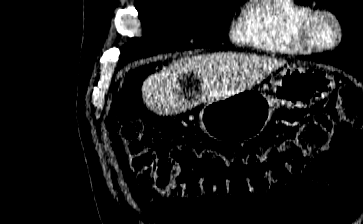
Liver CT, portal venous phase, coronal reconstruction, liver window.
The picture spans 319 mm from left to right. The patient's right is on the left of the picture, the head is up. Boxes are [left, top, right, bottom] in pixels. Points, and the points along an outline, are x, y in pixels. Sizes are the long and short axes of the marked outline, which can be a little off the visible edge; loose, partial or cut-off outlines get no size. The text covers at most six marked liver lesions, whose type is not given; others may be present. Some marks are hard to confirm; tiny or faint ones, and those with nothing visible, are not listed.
A rounded hypoattenuating lesion is seen mostly in the left hepatic lobe; it measures about 2.8 x 2.4 cm on this plane. It is hypoattenuating to the liver parenchyma by about 70 HU (30 versus 100 HU). Outline: 188,72 192,72 193,74 195,74 197,77 199,77 201,81 201,94 196,102 188,102 184,98 181,98 176,92 178,86 177,84 178,77 180,75 187,74.